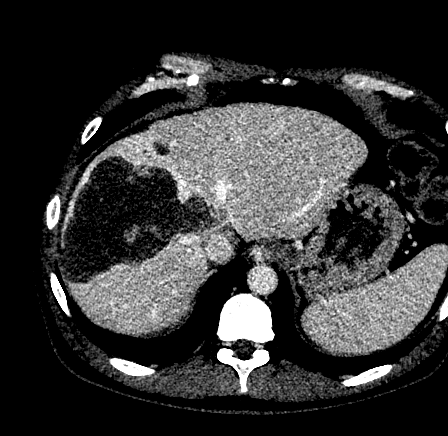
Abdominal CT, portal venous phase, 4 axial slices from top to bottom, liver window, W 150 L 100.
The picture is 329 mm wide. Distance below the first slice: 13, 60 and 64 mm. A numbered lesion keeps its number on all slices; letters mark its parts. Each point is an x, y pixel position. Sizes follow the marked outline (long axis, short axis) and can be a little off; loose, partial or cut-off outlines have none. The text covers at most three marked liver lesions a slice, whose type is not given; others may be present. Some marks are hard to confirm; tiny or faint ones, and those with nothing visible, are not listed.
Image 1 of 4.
Two focal liver lesions are marked on this slice. (1) 126 by 80 mm hypoattenuating lesion mainly in the right lobe, at (121, 215). (2) 12 by 9 mm oval hypoattenuating, poorly enhancing focal lesion in the liver, at (161, 148). Lesion 1 measures about 30 HU against about 120 HU in the liver around it. It is well circumscribed.
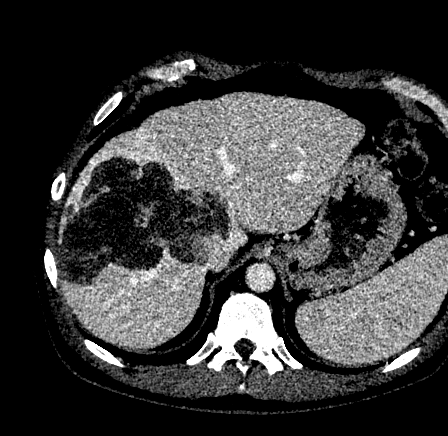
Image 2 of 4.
(1) Lobulated hypoattenuating lesion mainly in the right lobe, about 132 by 86 mm overall. It is hypoattenuating to the liver parenchyma by about 80 HU (40 versus 120 HU). It is partially enhancing.
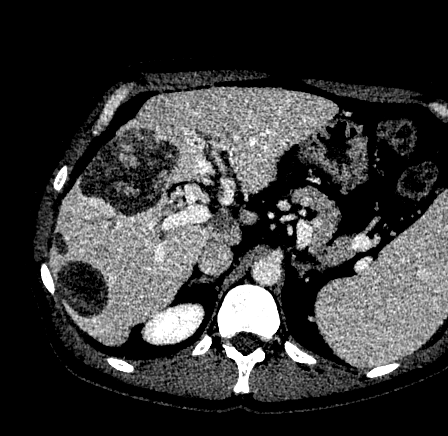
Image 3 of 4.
This slice shows four marked areas, which belong to three liver lesions. (1a) 77 by 59 mm oval hypoattenuating part mostly in the right hepatic lobe, abutting the liver capsule, at (129, 173). (3) 44 by 34 mm hypoattenuating lesion in the right liver lobe, posteriorly, at (83, 288). (1b) Rounded hypoattenuating part, 18 by 16 mm, in the liver, at (223, 223). Part 1a measures about 50 HU against about 115 HU in the liver around it. It enhances only in part, measuring from about 25 to 95 HU.
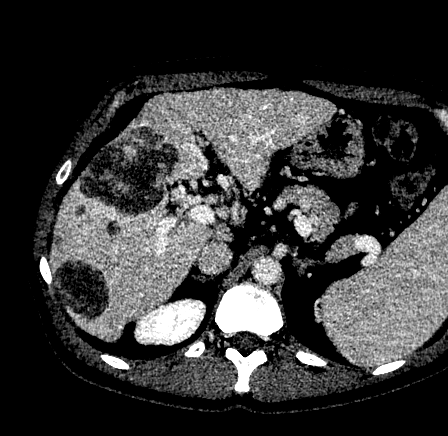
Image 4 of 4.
There are four marked areas on this slice; they are parts of two liver lesions. (1a) Ovoid hypoattenuating part, 77 by 58 mm, mainly in the right lobe, subcapsular, at (129, 174). (3) Ovoid hypoattenuating lesion, 47 by 36 mm, in the right hepatic lobe, toward the back, at (81, 288). (1b) Poorly enhancing, hypoattenuating part, 10 by 10 mm, in the right lobe, at (112, 227). Part 1a is hypoattenuating to the liver parenchyma by about 65 HU (50 versus 115 HU). It is partially enhancing, ranging from about 25 to 95 HU.
IMPRESSION: These slices show four marked liver lesions. The largest has a longest axial diameter of 135 mm over all slices, spans 167 mm from top to bottom and holds about 620 mL.